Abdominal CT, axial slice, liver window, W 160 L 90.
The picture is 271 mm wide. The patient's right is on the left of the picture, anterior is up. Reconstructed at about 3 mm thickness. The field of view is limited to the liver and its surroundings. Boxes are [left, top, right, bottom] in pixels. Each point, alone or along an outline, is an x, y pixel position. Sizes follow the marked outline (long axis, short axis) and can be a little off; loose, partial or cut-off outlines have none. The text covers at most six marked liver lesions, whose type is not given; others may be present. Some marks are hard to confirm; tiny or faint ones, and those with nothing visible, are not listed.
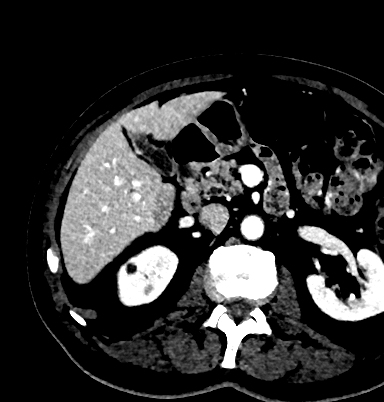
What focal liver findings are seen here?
A hypoattenuating lesion is seen in the right lobe. It is larger on the slices above.
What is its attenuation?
Its attenuation is about 95 HU; the adjacent liver is about 120 HU.
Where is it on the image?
Position: (160, 216).